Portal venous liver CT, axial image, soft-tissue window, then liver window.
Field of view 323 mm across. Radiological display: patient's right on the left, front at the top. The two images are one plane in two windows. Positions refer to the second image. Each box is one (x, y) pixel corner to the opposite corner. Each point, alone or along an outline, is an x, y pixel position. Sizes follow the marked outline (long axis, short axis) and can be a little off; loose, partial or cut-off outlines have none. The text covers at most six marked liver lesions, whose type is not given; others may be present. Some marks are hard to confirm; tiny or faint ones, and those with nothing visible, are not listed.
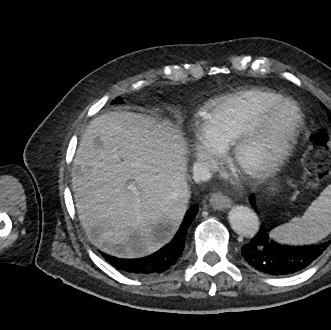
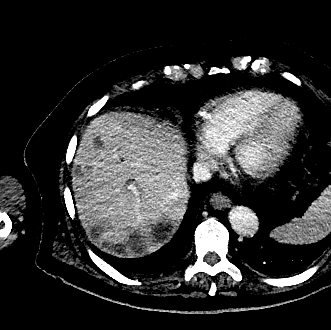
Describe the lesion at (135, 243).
Hypoattenuating, poorly enhancing lesion in the right hepatic lobe, subcapsular, about 8.6 x 2.4 cm overall. Its attenuation is about 35 HU; the adjacent liver is about 85 HU. It could be a cluster of lesions or two adjacent lesions that have merged.
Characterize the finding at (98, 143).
Hypoattenuating focal lesion in the right hepatic lobe, about 1.2 x 1.0 cm. It measures about 40 HU against about 85 HU in the liver around it.
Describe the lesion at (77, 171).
Hypoattenuating focal lesion in the right liver lobe, about 0.8 cm. It is too small to characterize.